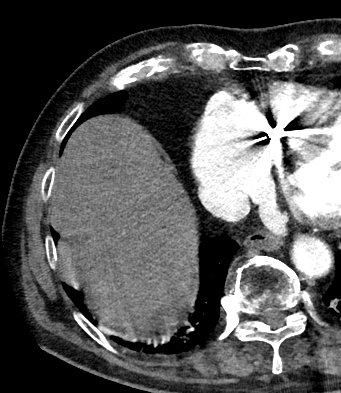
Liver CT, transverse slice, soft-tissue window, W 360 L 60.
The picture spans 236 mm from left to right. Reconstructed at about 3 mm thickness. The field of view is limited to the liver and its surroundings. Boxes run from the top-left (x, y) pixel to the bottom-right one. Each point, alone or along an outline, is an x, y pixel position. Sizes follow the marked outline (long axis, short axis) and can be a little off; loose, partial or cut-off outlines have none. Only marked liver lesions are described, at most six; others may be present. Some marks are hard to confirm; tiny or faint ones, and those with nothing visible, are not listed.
A hypoattenuating lesion is seen in the right liver lobe, toward the back. This slice passes near its upper end. It is hypoattenuating to the liver parenchyma by about 35 HU (20 versus 55 HU). It lies at (156, 322).